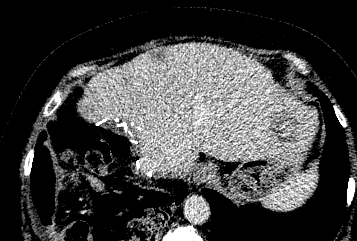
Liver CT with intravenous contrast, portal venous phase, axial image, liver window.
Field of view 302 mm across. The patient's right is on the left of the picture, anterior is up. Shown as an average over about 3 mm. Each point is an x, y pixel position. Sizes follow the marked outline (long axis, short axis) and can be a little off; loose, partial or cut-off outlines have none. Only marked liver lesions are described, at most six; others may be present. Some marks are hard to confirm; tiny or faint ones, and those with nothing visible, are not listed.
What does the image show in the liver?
Three marked liver lesions are seen on this slice. (1) 27 by 22 mm round hypoattenuating focal lesion in the liver, at (282, 126). (2) 14 by 12 mm rounded hypoattenuating, poorly enhancing focal lesion in the liver, at (159, 54). (3) Hypoattenuating focal lesion in the liver, at (126, 80). This slice passes near its upper end.
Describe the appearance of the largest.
Lesion 1's attenuation is about 70 HU; the adjacent liver is about 90 HU.